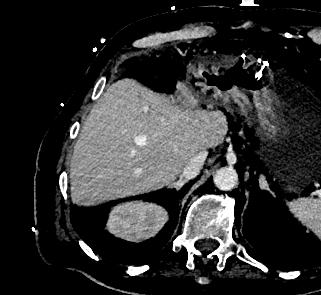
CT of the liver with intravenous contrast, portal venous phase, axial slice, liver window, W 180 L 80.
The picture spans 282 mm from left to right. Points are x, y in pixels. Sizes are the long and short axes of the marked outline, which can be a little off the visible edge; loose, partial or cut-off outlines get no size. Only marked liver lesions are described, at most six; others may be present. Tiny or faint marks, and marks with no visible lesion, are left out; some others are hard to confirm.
No focal liver lesion is marked on this slice.